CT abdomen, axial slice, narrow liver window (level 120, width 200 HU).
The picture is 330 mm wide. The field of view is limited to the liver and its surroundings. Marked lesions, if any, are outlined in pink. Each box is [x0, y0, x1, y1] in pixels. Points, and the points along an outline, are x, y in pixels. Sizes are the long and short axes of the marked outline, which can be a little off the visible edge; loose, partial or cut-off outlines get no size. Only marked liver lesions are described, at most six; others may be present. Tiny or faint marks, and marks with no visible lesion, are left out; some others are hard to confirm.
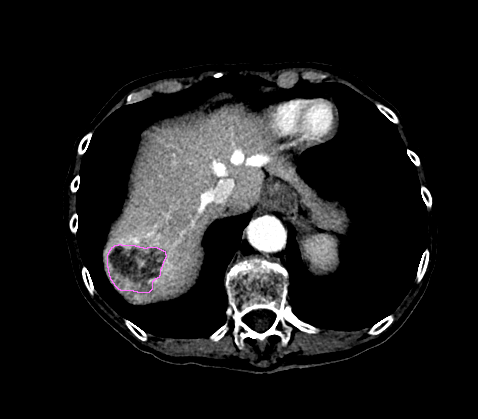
Findings: A rounded hypoattenuating mass lesion is seen in the right lobe, posteriorly; it measures about 41 x 36 mm on this slice. Its attenuation is about 75 HU; the adjacent liver is about 140 HU. Its attenuation is heterogeneous, from about 45 to 130 HU.
Summary: Rounded hypoattenuating mass lesion in the right lobe, up to 4.1 cm here.